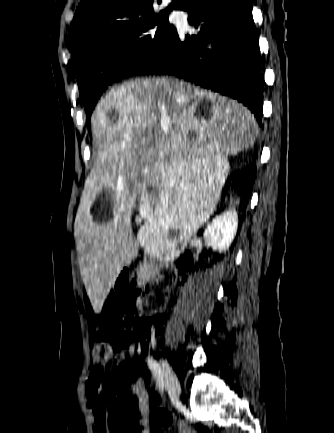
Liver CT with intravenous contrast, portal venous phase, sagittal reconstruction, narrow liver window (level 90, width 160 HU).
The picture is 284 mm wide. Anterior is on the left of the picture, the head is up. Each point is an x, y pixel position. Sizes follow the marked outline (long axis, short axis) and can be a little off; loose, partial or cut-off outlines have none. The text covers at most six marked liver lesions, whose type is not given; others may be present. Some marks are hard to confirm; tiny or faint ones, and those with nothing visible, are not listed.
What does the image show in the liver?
Five focal liver lesions are marked on this plane. (1) Oval hypoattenuating lesion, 34 by 20 mm, in the liver, at (102, 211). (2) Round poorly enhancing, hypoattenuating focal lesion, 21 by 19 mm, in the liver, at (203, 108). (3) Hypoattenuating lesion, in the liver, at (112, 116). (4) Rounded hypoattenuating focal lesion, 11 by 10 mm, in the liver, at (174, 234). (5) Hypoattenuating lesion in the liver, at (191, 135). This plane passes near its edge.
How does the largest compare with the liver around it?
Lesion 1's attenuation is about 40 HU; the adjacent liver is about 110 HU. Its margin is well defined.